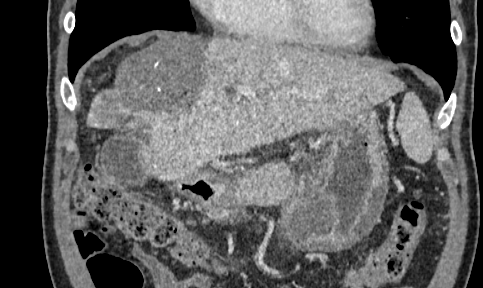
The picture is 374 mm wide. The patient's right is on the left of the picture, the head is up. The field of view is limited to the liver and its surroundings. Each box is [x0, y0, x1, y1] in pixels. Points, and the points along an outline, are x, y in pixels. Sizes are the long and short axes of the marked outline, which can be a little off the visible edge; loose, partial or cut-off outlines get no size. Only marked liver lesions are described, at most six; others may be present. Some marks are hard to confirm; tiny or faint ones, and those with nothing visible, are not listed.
Liver CT with intravenous contrast, portal venous phase, coronal reformat, soft-tissue window.
On this image: Hypoattenuating mass mainly in the right lobe, abutting the liver capsule, about 104 x 53 mm. Its attenuation is about 40 HU; the adjacent liver is about 100 HU. It is partially enhancing, ranging from about 15 to 80 HU. Position: [89, 35, 200, 127].
Conclusion: Hypoattenuating mass mainly in the right lobe, 10.4 cm on this plane.